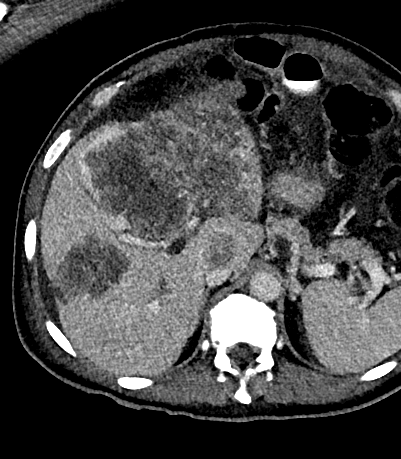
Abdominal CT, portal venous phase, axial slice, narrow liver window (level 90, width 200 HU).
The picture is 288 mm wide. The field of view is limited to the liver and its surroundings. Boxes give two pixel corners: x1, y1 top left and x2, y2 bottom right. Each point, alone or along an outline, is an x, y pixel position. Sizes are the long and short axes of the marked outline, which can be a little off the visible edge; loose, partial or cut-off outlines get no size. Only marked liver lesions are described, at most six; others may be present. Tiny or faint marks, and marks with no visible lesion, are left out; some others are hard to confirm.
- Findings: There are three marked areas on this slice; they are parts of two liver lesions. (1a) Poorly enhancing, hypoattenuating part, 123 by 108 mm, in the liver, within x1=86 y1=94 x2=248 y2=236. (2) 58 by 41 mm poorly enhancing, hypoattenuating lesion in the right liver lobe, within x1=54 y1=235 x2=128 y2=302. (1b) 26 by 22 mm hypoattenuating part in the liver, within x1=204 y1=233 x2=235 y2=267.
- Appearance: Part 1a is hypoattenuating to the liver parenchyma by about 40 HU (60 versus 100 HU).
- Impression: Multiple liver lesions in both lobes, up to 12.3 cm here. All are hypoattenuating to the liver.